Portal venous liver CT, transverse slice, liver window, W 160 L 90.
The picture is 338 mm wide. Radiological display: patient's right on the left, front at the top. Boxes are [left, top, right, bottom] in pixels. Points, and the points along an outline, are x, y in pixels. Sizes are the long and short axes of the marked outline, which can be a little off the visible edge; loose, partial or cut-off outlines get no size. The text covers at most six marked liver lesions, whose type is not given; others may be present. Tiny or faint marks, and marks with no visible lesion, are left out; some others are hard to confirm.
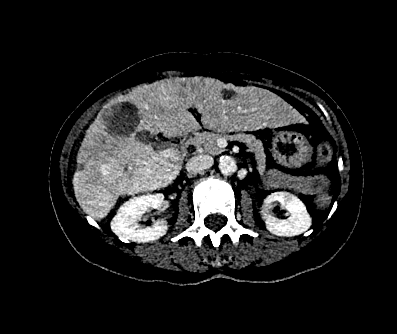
This slice shows at least three marked areas, which belong to at least two liver lesions. (1a) 33 by 31 mm hypoattenuating, poorly enhancing part in the right lobe, toward the front, outline 118,102 129,102 136,107 138,112 139,122 137,127 135,131 128,136 115,136 108,133 102,119 102,114 104,111 111,105. (1b) 13 by 10 mm poorly enhancing, hypoattenuating part in the right hepatic lobe, outline 139,131 147,131 149,133 150,137 147,142 142,142 136,138 136,133. (2) 13 by 10 mm ovoid hypoattenuating focal lesion in the left liver lobe, outline 226,88 232,89 235,92 235,95 228,99 223,98 221,91. Part 1a's attenuation is about 45 HU; the adjacent liver is about 100 HU.